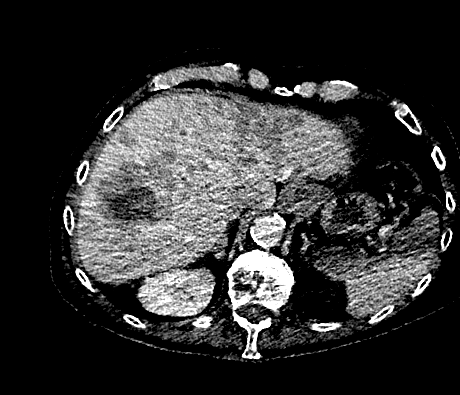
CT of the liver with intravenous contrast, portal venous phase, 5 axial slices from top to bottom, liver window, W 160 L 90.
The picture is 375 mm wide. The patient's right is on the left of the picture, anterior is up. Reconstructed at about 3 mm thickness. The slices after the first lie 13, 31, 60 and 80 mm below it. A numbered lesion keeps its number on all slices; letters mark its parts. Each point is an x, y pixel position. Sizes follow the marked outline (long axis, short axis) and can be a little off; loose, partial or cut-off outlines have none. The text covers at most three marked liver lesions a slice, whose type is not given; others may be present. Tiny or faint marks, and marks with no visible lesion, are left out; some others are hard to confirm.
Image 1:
This slice shows four marked areas, which belong to two liver lesions. (1) Large lobulated hypoattenuating mass lesion, in the left liver lobe, at (257, 132). (2a) Hypoattenuating part in the right liver lobe, at (125, 199). It is larger on the slices below. (2b) Lobulated hypoattenuating part mainly in the right lobe, at (167, 157). This slice passes near its upper end. Lesion 1 measures about 85 HU against about 105 HU in the liver around it. It may consist of adjoining lesions.
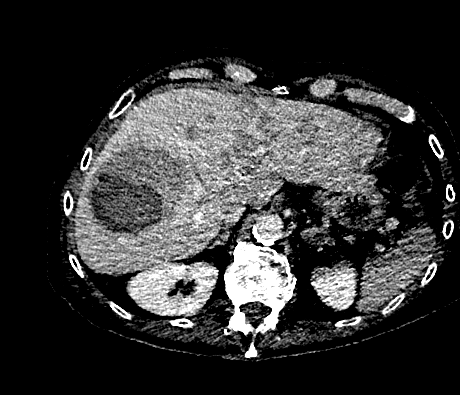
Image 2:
There are at least four marked areas on this slice; they are parts of at least three liver lesions. (2) Hypoattenuating mass lesion, 86 by 66 mm, mainly in the right lobe, at (124, 197). (1a) Part with heterogeneous contrast enhancement, in the left lobe, at (256, 127). (3) Hypoattenuating lesion, 9 mm, in the liver, at (192, 133). Lesion 2's attenuation is about 70 HU; the adjacent liver is about 110 HU.
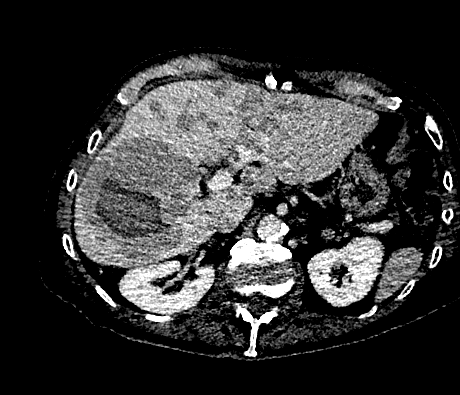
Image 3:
This slice shows six marked areas, which belong to five liver lesions. (2) Large hypoattenuating lesion, mainly in the right lobe, at (140, 190). (1) Faintly hypoattenuating lesion, in the left liver lobe, at (258, 113). (4a) Lobulated hypoattenuating part, in the liver, at (185, 122). Lesion 2 is hypoattenuating to the liver parenchyma by about 30 HU (80 versus 110 HU). It enhances unevenly, from about 40 to 105 HU.
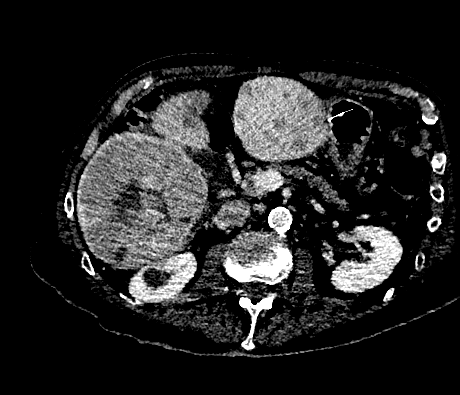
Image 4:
This slice shows at least three marked liver lesions. (2) Rounded hypoattenuating mass lesion, 109 by 102 mm, mainly in the right lobe, at (141, 197). (4) Hypoattenuating mass lesion, 32 by 14 mm, in the liver, at (191, 113). (5) Hypoattenuating lesion in the left hepatic lobe, at (278, 123). Lesion 2 is hypoattenuating to the liver parenchyma by about 25 HU (85 versus 110 HU). It shows heterogeneous contrast enhancement, from about 40 to 115 HU.
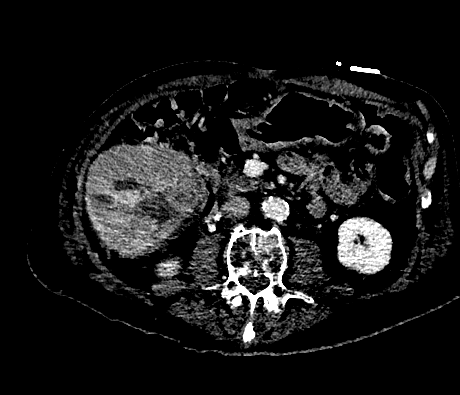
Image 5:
(2) Lesion mainly in the right lobe, subcapsular, about 91 by 79 mm. It enhances only in part, measuring from about 35 to 110 HU.
Impression: These slices show seven marked liver lesions in both lobes.